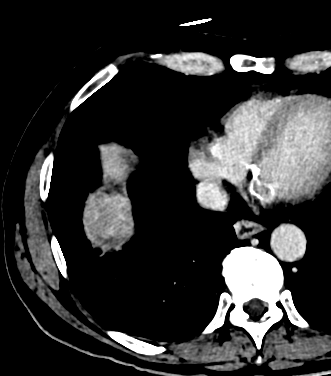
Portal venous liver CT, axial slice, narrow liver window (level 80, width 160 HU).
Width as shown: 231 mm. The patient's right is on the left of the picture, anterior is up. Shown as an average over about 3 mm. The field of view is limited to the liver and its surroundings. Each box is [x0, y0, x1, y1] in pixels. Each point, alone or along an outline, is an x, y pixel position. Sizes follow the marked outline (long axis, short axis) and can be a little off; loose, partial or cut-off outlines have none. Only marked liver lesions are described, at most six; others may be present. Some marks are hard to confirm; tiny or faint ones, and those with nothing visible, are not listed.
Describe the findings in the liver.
A hypoattenuating mass is seen in the right lobe, subcapsular. It is larger on the slices below.
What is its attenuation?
Its attenuation is about 95 HU; the adjacent liver is about 115 HU.
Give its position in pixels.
Location on the image: (110, 216).